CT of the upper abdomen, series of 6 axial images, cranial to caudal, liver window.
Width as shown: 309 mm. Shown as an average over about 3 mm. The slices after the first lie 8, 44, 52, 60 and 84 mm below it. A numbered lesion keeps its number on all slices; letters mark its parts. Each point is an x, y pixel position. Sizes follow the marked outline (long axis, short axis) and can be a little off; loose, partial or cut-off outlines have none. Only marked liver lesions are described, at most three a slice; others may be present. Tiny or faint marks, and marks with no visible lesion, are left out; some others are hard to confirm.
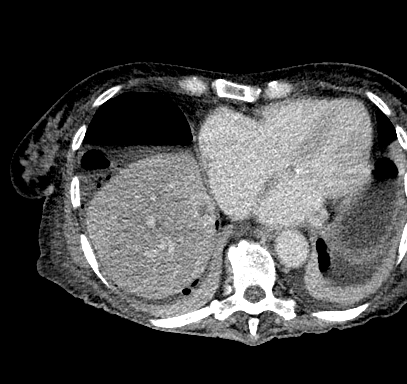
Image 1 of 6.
(1) This slice shows a rounded hypoattenuating lesion in the liver, about 11 by 10 mm. It measures about 50 HU against about 75 HU in the liver around it. It lies at (204, 209).
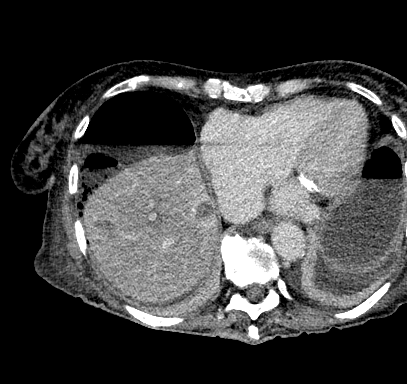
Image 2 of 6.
Two focal liver lesions are marked on this slice. (1) Rounded hypoattenuating lesion, 15 by 13 mm, in the liver, at (204, 210). (2) 14 by 11 mm hypoattenuating focal lesion in the right hepatic lobe, at (106, 227). Lesion 1 is hypoattenuating to the liver parenchyma by about 35 HU (40 versus 75 HU).
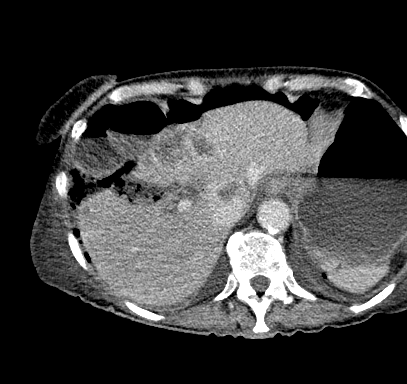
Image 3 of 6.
There are three marked areas on this slice; they are parts of two liver lesions. (3a) Hypoattenuating part, 28 by 22 mm, in the liver, at (167, 148). (3b) Oval hypoattenuating part, 18 by 13 mm, in the liver, at (200, 145). (4) 17 by 12 mm oval hypoattenuating focal lesion in the liver, at (226, 192). Part 3a measures about 45 HU against about 70 HU in the liver around it.
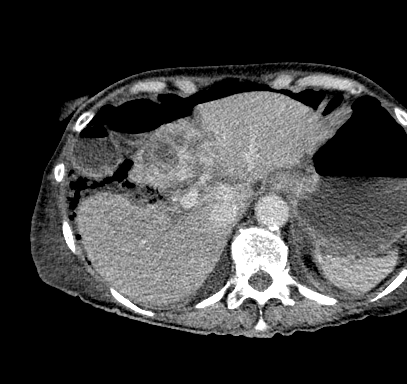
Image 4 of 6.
Two focal liver lesions are marked on this slice. (3) Hypoattenuating lesion mostly in the right hepatic lobe, at (163, 151). (5) Hypoattenuating lesion in the liver, at (195, 123). Lesion 3 measures about 45 HU against about 70 HU in the liver around it.
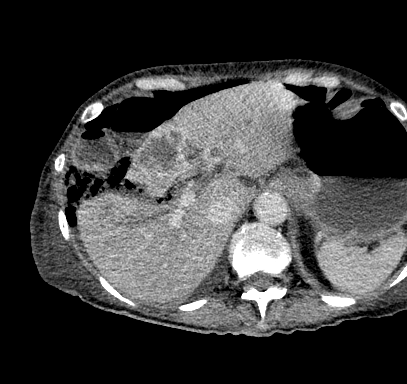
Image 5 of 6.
One marked liver lesion appears as at least two separate parts on this slice. (3a) Ovoid hypoattenuating part, 37 by 28 mm, mostly in the right hepatic lobe, at (162, 151). (3b) Hypoattenuating part, in the liver, at (192, 152). Part 3a is hypoattenuating to the liver parenchyma by about 35 HU (40 versus 75 HU).
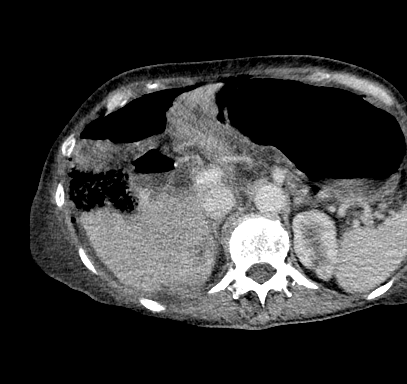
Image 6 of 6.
(6) Hypoattenuating lesion in the right lobe. It is larger on the slices above. Its attenuation is about 50 HU; the adjacent liver is about 70 HU. Location on the image: (200, 250).
Impression: Six marked liver lesions are seen on these slices.